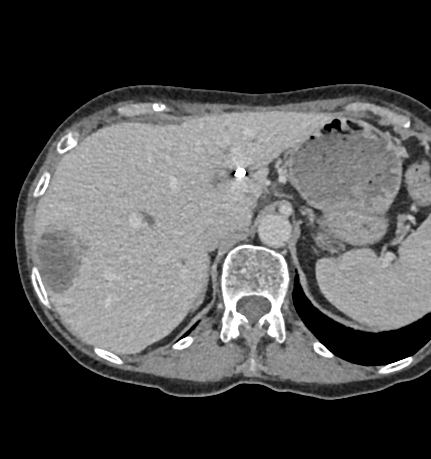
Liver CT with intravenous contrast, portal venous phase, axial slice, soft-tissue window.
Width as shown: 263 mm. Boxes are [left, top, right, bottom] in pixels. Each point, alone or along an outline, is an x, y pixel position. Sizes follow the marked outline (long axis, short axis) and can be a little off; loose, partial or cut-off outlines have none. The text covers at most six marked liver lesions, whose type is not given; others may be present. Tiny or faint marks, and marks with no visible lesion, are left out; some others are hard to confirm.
Hypoattenuating, poorly enhancing lesion in the right lobe, about 40 x 32 mm. It measures about 35 HU against about 100 HU in the liver around it. Position: [34, 227, 87, 291].